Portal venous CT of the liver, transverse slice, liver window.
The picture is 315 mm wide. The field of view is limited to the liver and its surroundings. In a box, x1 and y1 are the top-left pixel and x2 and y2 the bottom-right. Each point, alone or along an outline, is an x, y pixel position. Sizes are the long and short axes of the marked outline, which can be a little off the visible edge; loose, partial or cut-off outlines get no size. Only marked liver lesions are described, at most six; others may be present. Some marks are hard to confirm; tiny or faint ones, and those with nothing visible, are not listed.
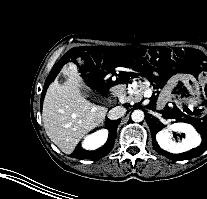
{"findings": "There is a round poorly enhancing, hypoattenuating lesion in the right lobe, measuring about 18 by 16 mm.", "appearance": "Its attenuation is about 55 HU; the adjacent liver is about 115 HU. It is well circumscribed.", "position": "Its outline runs through 60,73 65,74 67,76 67,79 62,84 60,84 57,80 57,78.", "impression": "Round poorly enhancing, hypoattenuating lesion in the right lobe, up to 1.8 cm here."}